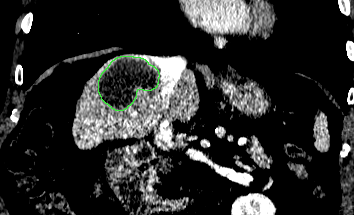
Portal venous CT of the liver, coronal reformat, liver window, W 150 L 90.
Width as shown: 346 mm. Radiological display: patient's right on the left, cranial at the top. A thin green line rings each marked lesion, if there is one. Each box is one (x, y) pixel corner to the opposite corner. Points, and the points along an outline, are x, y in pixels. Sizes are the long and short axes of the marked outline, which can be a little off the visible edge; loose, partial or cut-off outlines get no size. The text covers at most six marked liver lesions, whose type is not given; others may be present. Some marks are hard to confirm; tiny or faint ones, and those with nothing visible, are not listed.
On this image: This plane shows a hypoattenuating lesion in the liver, about 6.0 x 4.7 cm. Its attenuation is about 30 HU; the adjacent liver is about 100 HU. It is well defined.
IMPRESSION: Hypoattenuating lesion in the liver, 6.0 cm on this plane.